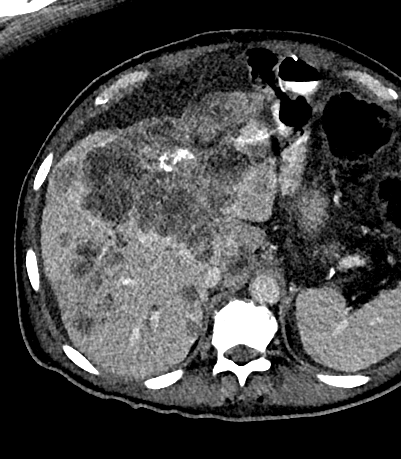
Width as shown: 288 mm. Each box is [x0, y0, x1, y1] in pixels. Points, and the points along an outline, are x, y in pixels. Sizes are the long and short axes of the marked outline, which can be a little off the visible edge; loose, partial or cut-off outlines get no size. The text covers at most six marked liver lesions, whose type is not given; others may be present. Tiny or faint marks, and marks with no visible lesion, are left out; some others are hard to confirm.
Liver CT with intravenous contrast, portal venous phase, axial slice, liver window, W 200 L 90.
There are eight marked areas on this slice; they are parts of five liver lesions. (1a) Large hypoattenuating part, in the liver, at (119, 185). (2a) Hypoattenuating part, in the right hepatic lobe, at (90, 262). (1b) 26 by 23 mm hypoattenuating part in the liver, outline 239,247 244,247 250,252 250,264 244,273 234,277 227,277 223,274 217,257 223,251 234,250. (2b) Hypoattenuating part, 23 by 19 mm, in the right liver lobe, posteriorly, outline 83,307 85,307 89,313 94,314 98,318 104,318 104,320 97,323 89,333 80,332 73,323 77,312. (3) Hypoattenuating lesion, 14 by 12 mm, in the liver, outline 186,286 193,286 197,291 198,297 193,302 185,300 181,295 181,290. (4) 12 by 10 mm hypoattenuating lesion in the liver, outline 189,322 195,322 199,324 201,331 196,335 190,335 186,329. Part 1a measures about 65 HU against about 105 HU in the liver around it. It is partially enhancing, ranging from about 30 to 95 HU. It could be a cluster of lesions or two adjacent lesions that have merged.